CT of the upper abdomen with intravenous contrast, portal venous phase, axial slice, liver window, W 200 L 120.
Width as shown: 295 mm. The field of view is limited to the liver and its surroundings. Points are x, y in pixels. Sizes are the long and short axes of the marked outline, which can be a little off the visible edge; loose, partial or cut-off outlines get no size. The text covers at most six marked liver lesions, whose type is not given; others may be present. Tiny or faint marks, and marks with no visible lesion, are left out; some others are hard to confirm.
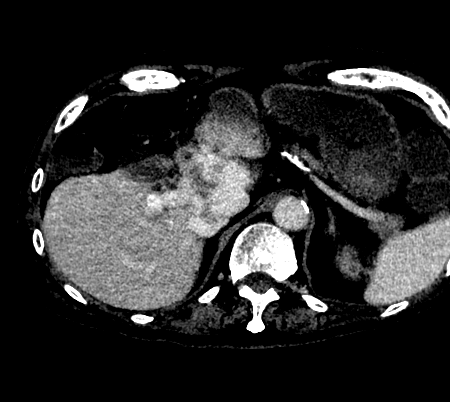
This slice shows a lesion with heterogeneous contrast enhancement in the liver, subcapsular. This slice passes near its lower end. It ranges from about 95 to 190 HU. Location on the image: (219, 183).